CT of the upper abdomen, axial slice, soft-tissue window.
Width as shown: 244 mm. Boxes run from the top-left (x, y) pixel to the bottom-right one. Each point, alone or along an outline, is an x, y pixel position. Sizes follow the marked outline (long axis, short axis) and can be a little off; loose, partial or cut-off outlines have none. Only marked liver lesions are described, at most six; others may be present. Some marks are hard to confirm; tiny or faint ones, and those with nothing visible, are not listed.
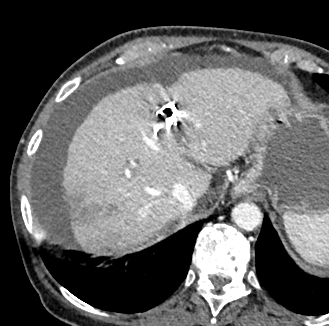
This slice shows a lobulated hypoattenuating lesion in the right hepatic lobe, about 3.6 x 2.4 cm overall. Its attenuation is about 80 HU; the adjacent liver is about 120 HU. It may consist of adjoining lesions. Its outline runs through 79,193 82,193 85,196 86,200 90,203 97,203 101,205 113,204 116,205 117,210 111,215 100,218 92,223 79,224 73,220 70,209 72,198.